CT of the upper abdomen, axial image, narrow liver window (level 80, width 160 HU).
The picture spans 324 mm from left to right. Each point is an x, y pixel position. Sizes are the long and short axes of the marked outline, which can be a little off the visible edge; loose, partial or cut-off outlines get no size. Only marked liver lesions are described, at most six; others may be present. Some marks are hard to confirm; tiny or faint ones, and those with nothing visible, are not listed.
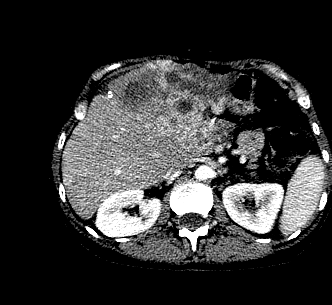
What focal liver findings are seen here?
One marked liver lesion appears as at least two separate parts on this slice. (1a) Hypoattenuating part mostly in the left hepatic lobe, 10.6 x 3.6 cm overall, at (136, 92). (1b) Hypoattenuating part, in the left hepatic lobe, at (185, 105).
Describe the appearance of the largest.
Part 1a measures about 55 HU against about 85 HU in the liver around it. It may consist of adjoining lesions.